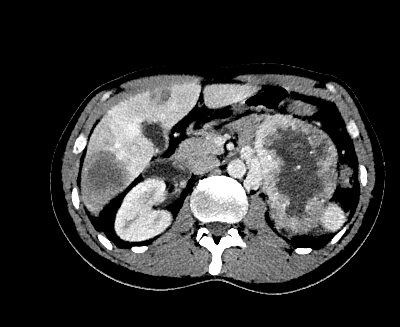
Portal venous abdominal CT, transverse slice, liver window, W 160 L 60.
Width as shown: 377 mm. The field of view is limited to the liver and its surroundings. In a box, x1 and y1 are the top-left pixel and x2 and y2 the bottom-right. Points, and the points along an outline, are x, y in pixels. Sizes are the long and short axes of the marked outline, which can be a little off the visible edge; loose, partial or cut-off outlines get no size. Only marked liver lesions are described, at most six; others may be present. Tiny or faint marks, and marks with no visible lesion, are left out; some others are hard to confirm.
On this image: This slice shows two marked liver lesions. (1) Round hypoattenuating, poorly enhancing mass, 45 by 43 mm, in the right lobe, outline 94,151 110,152 114,156 115,159 123,166 126,173 126,180 123,185 113,191 101,194 89,194 85,191 83,186 83,174 85,162 88,155. (2) 20 by 17 mm hypoattenuating focal lesion in the liver, outline 156,88 165,88 169,90 170,96 165,103 157,104 151,100 150,92. Lesion 1 measures about 50 HU against about 85 HU in the liver around it.
IMPRESSION: Two liver lesions, the largest 4.5 cm on this slice.